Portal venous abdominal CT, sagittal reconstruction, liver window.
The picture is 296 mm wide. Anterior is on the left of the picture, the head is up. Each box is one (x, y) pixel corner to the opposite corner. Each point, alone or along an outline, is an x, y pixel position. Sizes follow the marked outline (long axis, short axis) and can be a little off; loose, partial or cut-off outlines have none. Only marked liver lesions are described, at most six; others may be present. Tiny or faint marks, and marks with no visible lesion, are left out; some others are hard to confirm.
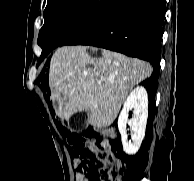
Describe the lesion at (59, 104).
Mildly hypoattenuating focal lesion in the liver. It measures about 80 HU against about 95 HU in the liver around it.
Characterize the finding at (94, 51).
Hypoattenuating, poorly enhancing lesion mainly in the right lobe, about 2.7 x 2.0 cm. Its attenuation is about 45 HU; the adjacent liver is about 95 HU.
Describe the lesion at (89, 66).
Round hypoattenuating lesion in the right lobe, about 1.2 x 1.0 cm. Its attenuation is about 60 HU; the adjacent liver is about 95 HU.